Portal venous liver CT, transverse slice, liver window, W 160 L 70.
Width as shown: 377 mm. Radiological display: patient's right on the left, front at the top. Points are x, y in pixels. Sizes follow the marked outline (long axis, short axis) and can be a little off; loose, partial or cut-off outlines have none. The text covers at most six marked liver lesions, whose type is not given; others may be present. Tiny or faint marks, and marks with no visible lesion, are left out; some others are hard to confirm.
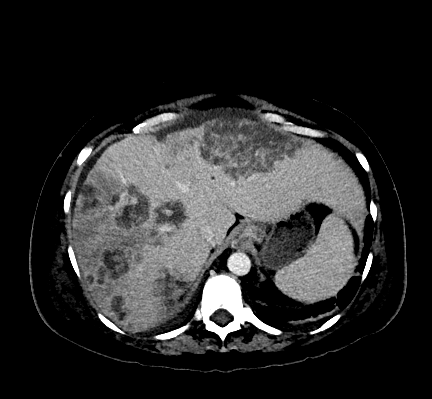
FINDINGS: There are at least five marked areas on this slice; they are parts of at least two liver lesions. (1a) Large hypoattenuating part mostly in the right hepatic lobe, at (96, 202). (1b) Large poorly enhancing, hypoattenuating part in the left lobe, at (241, 143). (2) 38 x 31 mm hypoattenuating, poorly enhancing mass mostly in the right hepatic lobe, at (171, 285). (1c) 22 x 15 mm hypoattenuating part in the right liver lobe, posteriorly, at (118, 310). (1d) Hypoattenuating part, in the liver, at (161, 136). Part 1a is hypoattenuating to the liver parenchyma by about 30 HU (50 versus 80 HU). It is partially enhancing, ranging from about 25 to 80 HU. Its outline is notched, as when neighboring lesions touch.
IMPRESSION: Multiple liver lesions in both lobes. All are hypoattenuating to the liver.